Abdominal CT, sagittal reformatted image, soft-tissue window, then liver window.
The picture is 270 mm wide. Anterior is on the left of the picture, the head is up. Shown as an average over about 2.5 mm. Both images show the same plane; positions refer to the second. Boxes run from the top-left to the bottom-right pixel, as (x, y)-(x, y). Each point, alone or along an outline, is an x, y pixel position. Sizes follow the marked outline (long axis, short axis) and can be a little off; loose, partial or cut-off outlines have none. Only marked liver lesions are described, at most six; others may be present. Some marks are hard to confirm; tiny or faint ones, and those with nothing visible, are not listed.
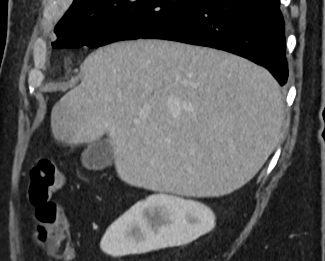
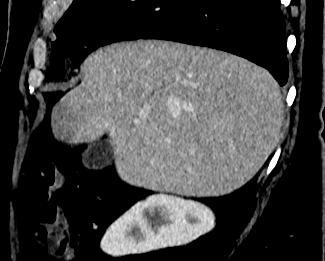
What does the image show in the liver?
There is an ovoid hypoattenuating lesion in the right liver lobe, toward the front, abutting the liver capsule, measuring about 31 x 19 mm.
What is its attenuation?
It is hypoattenuating to the liver parenchyma by about 20 HU (55 versus 75 HU).
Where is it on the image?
Its edge follows (59, 104) (66, 106) (69, 110) (73, 112) (75, 117) (72, 123) (72, 129) (74, 131) (74, 134) (69, 140) (60, 139) (55, 133) (54, 111).